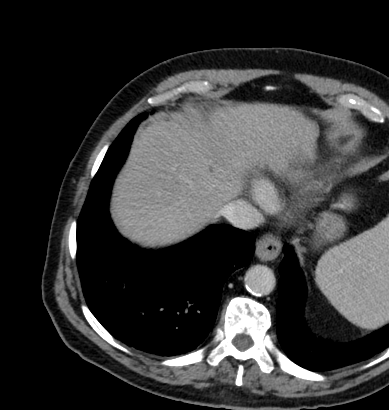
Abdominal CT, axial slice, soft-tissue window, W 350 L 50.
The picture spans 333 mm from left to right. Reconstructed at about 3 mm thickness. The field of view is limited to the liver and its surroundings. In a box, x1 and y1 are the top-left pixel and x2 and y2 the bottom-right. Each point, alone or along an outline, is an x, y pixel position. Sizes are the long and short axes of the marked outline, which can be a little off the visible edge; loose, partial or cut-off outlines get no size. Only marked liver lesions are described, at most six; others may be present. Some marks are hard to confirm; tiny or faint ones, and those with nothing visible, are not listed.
Hypoattenuating focal lesion in the left hepatic lobe, about 0.4 cm. It is too small to characterize. Its bounding box is x1=209 y1=167 x2=212 y2=171.